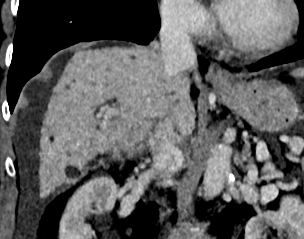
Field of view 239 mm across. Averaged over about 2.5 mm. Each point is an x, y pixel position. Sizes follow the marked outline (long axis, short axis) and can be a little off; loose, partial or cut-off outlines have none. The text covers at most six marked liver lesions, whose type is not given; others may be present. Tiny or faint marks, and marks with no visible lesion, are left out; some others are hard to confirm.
Portal venous liver CT, coronal reconstruction, liver window, W 200 L 80.
- Findings: At least two marked liver lesions are seen on this plane. (1) Hypoattenuating focal lesion, 12 x 10 mm, in the right liver lobe, at (71, 171). (2) 6 mm hypoattenuating lesion in the right lobe, at (51, 138). Lesion 2 is too small to characterize.
- Appearance: Lesion 1's attenuation is about 15 HU; the adjacent liver is about 90 HU. It is well circumscribed.
- Impression: Multiple liver lesions in the right lobe, up to 1.2 cm here.